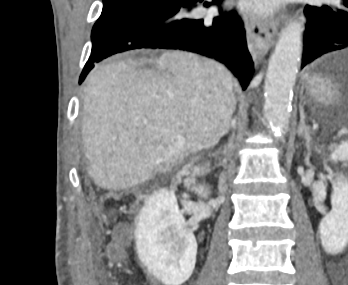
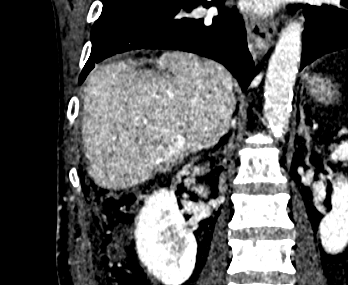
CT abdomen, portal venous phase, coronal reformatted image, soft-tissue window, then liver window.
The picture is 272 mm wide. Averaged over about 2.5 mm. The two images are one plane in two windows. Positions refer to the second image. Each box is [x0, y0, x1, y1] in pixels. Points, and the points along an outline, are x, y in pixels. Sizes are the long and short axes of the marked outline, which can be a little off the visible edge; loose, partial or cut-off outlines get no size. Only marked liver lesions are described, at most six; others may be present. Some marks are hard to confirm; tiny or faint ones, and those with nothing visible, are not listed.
- Findings: No liver lesion is outlined on this plane. Liver attenuation is about 115 HU.